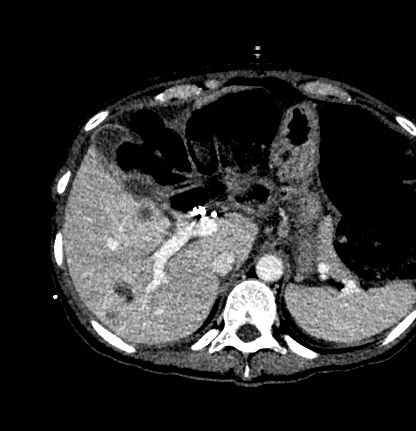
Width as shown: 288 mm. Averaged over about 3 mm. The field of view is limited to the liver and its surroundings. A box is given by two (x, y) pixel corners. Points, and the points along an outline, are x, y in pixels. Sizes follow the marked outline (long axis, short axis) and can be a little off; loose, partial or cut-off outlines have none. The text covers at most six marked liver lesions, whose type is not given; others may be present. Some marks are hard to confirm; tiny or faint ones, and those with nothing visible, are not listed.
Portal venous abdominal CT, transverse slice, liver window.
{"findings": "Three marked liver lesions are seen on this slice. (1) Poorly enhancing, hypoattenuating lesion, 16 by 11 mm, in the right liver lobe, posteriorly, outline (120, 281) (123, 281) (130, 286) (132, 292) (132, 299) (130, 301) (126, 301) (116, 293) (114, 286). (2) 11 by 10 mm hypoattenuating lesion in the right hepatic lobe, outline (143, 205) (149, 206) (152, 210) (152, 214) (148, 219) (142, 219) (139, 216) (139, 209). (3) Hypoattenuating lesion, in the right liver lobe, toward the back, at (110, 315). It is larger on the slices below.", "appearance": "Lesion 1 measures about 60 HU against about 125 HU in the liver around it. It is well circumscribed.", "impression": "Three liver lesions in the right lobe, the largest 1.6 cm on this slice. All are hypoattenuating to the liver."}